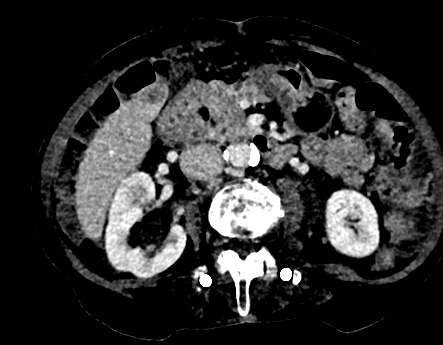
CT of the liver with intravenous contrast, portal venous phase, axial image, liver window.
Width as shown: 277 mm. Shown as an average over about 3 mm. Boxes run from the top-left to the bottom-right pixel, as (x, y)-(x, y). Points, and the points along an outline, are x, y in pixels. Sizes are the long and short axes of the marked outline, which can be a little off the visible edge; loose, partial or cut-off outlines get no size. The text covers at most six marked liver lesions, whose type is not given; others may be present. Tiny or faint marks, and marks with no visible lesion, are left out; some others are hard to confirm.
{"findings": "Ovoid hypoattenuating focal lesion in the liver, about 1.4 x 0.8 cm.", "appearance": "It measures about 70 HU against about 95 HU in the liver around it.", "position": "Its outline runs through (154, 88) (160, 88) (162, 90) (161, 99) (157, 101) (144, 101) (142, 99) (142, 93) (144, 91) (151, 91).", "impression": "Ovoid hypoattenuating focal lesion in the liver, 1.4 cm on this slice."}